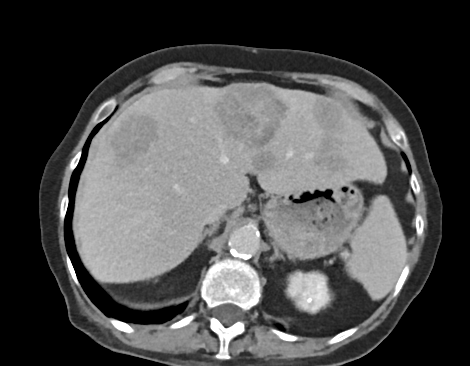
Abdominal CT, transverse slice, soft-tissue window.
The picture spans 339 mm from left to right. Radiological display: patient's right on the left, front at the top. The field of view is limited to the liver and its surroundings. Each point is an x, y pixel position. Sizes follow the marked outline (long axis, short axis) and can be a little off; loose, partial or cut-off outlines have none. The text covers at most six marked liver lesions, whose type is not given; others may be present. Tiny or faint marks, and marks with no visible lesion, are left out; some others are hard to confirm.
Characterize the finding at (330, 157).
Lobulated hypoattenuating lesion in the left liver lobe, about 5.6 x 2.3 cm overall. It is hypoattenuating to the liver parenchyma by about 25 HU (80 versus 105 HU). It could be a cluster of lesions or two adjacent lesions that have merged.
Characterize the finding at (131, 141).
Oval hypoattenuating lesion in the liver, about 4.3 x 3.1 cm. It is hypoattenuating to the liver parenchyma by about 25 HU (75 versus 100 HU).
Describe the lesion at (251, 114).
Hypoattenuating lesion in the left lobe, subcapsular, about 6.6 x 4.8 cm overall. It is hypoattenuating to the liver parenchyma by about 30 HU (75 versus 105 HU). It could be a cluster of lesions or two adjacent lesions that have merged.